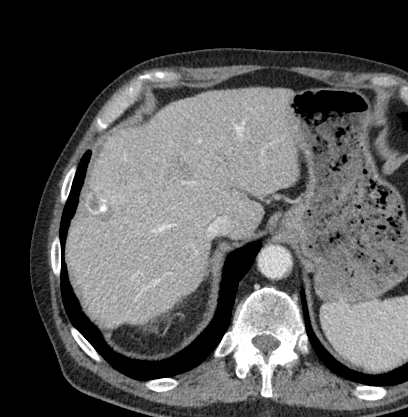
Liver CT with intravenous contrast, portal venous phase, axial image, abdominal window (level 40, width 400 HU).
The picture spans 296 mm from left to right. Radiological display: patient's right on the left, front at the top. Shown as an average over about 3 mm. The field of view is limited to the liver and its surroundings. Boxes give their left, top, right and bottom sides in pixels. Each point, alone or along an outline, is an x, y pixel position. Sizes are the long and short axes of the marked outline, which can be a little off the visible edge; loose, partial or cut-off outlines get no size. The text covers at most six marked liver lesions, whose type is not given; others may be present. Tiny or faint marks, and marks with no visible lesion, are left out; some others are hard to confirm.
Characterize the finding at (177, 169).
Hypoattenuating focal lesion in the liver. It is larger on the slices above. Its attenuation is about 85 HU; the adjacent liver is about 105 HU.
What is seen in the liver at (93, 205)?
Hypoattenuating lesion in the right lobe. It is hypoattenuating to the liver parenchyma by about 35 HU (70 versus 105 HU).